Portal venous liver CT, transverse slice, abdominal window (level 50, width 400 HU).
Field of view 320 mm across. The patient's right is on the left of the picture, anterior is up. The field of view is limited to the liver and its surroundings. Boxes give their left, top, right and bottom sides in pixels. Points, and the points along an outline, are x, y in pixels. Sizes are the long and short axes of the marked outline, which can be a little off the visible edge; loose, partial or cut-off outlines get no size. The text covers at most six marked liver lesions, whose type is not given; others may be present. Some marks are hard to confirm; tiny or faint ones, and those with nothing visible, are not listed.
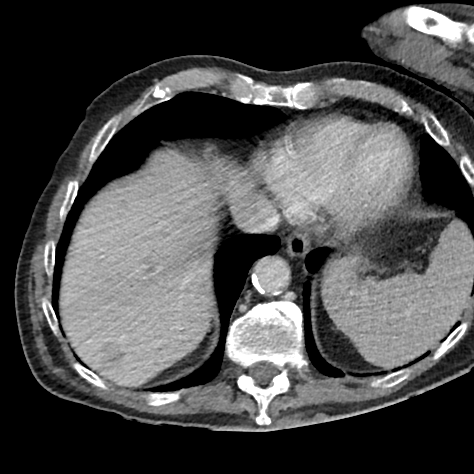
- Findings: There is a round hypoattenuating lesion in the right lobe, toward the back, measuring about 1.8 x 1.6 cm.
- Appearance: It is hypoattenuating to the liver parenchyma by about 25 HU (95 versus 120 HU).
- Position: Its bounding box is left=101, top=343, right=123, bottom=368.
- Impression: Round hypoattenuating lesion in the right lobe, 1.8 cm on this slice.